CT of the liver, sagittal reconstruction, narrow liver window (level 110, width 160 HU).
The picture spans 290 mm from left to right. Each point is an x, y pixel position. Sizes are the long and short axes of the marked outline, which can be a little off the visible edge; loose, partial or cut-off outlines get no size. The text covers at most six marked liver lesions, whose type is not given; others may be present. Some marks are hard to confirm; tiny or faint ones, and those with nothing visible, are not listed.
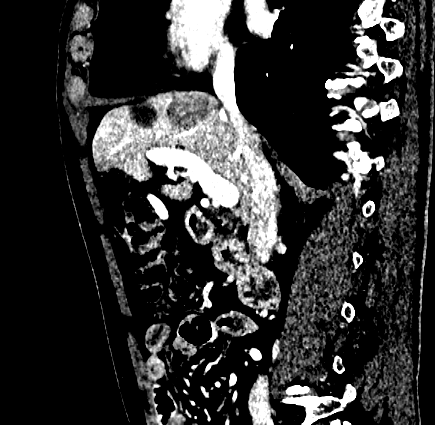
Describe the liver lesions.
Two focal liver lesions are marked on this plane. (1) 3.0 x 2.1 cm oval hypoattenuating lesion mostly in the left hepatic lobe, at (187, 112). (2) 2.0 x 1.7 cm rounded hypoattenuating lesion in the left lobe, at (143, 114).
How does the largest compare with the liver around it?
Lesion 1 is hypoattenuating to the liver parenchyma by about 50 HU (100 versus 150 HU).